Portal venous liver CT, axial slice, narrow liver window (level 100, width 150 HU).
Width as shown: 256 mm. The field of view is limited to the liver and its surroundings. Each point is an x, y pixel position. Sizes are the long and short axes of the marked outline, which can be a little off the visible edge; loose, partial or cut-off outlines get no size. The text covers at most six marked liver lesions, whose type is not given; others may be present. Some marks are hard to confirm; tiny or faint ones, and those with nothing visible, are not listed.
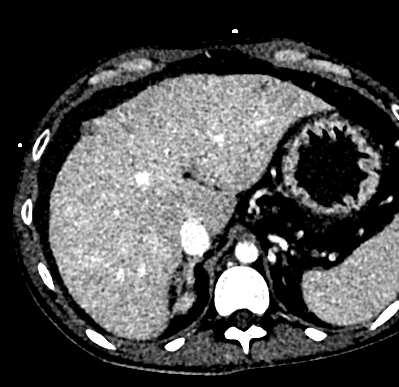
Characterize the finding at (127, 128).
Hypoattenuating focal lesion in the liver.
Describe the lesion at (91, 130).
Hypoattenuating focal lesion in the right lobe, toward the front.
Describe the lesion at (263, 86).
Hypoattenuating lesion in the left lobe, about 4 mm. At this size it is too small to characterize.